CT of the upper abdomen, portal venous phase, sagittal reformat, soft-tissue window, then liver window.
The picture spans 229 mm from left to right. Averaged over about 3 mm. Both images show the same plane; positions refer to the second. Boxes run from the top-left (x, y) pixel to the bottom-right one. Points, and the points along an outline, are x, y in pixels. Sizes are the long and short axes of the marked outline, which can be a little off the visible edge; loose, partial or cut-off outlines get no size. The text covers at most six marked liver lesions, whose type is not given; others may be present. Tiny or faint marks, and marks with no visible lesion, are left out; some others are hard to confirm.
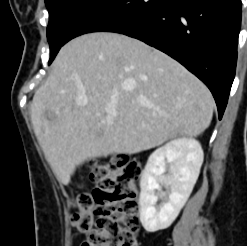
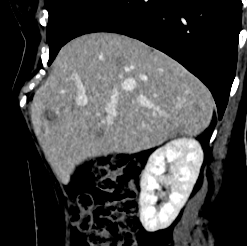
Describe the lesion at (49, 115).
Hypoattenuating focal lesion in the liver, about 1.6 x 1.2 cm. It is hypoattenuating to the liver parenchyma by about 30 HU (80 versus 110 HU).
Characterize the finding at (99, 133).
Hypoattenuating lesion in the right lobe, about 0.9 cm.